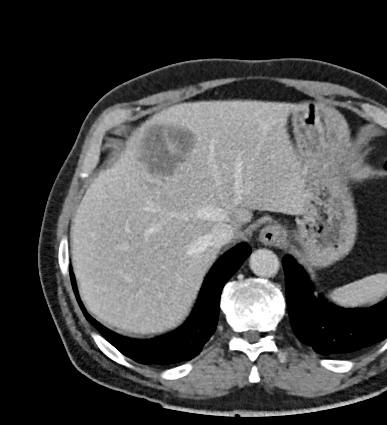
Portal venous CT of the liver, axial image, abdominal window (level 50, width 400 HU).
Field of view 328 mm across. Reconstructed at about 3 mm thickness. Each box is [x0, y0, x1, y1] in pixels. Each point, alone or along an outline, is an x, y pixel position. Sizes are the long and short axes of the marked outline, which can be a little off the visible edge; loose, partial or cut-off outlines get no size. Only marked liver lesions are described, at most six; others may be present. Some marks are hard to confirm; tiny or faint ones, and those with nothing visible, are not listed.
Findings: This slice shows a rounded poorly enhancing, hypoattenuating mass in the liver, about 53 by 47 mm. Its attenuation is about 45 HU; the adjacent liver is about 110 HU. Outline: 153,123 161,123 185,128 194,135 195,140 192,149 185,160 170,175 150,173 137,159 137,147 140,138 146,127.
Conclusion: Rounded poorly enhancing, hypoattenuating mass, 5.3 cm, in the liver.